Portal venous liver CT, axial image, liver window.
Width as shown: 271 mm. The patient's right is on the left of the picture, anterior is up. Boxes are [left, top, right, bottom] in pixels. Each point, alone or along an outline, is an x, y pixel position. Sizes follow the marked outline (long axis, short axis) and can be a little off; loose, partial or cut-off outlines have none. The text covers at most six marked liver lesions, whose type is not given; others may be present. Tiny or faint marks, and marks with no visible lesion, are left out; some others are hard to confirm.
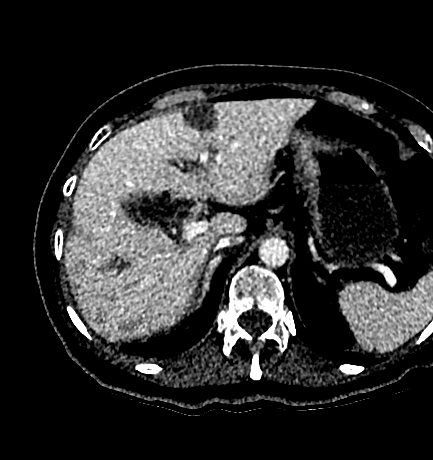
This slice shows at least two marked liver lesions. (1) Round hypoattenuating, poorly enhancing focal lesion, 21 x 18 mm, mostly in the left hepatic lobe, outline 203,103 211,105 215,110 215,124 212,129 205,131 201,131 190,125 184,117 186,110 190,106 200,106. (2) Hypoattenuating focal lesion, in the right hepatic lobe, at (118, 264). Lesion 1's attenuation is about 55 HU; the adjacent liver is about 135 HU. It is well circumscribed.